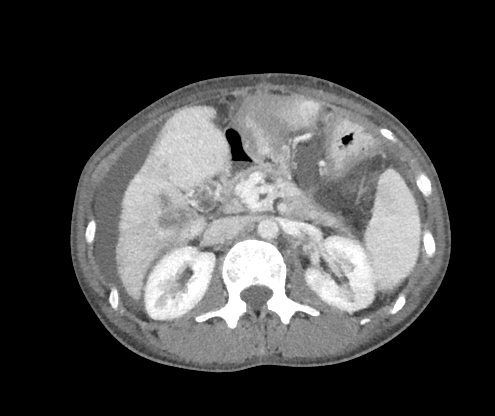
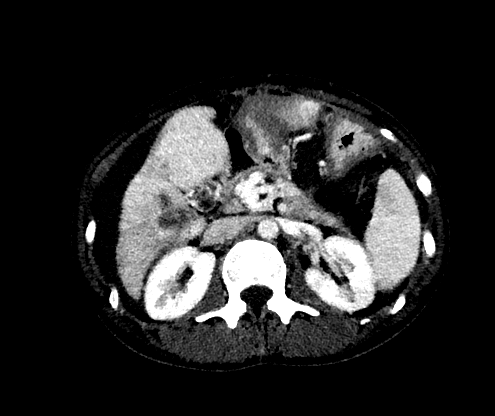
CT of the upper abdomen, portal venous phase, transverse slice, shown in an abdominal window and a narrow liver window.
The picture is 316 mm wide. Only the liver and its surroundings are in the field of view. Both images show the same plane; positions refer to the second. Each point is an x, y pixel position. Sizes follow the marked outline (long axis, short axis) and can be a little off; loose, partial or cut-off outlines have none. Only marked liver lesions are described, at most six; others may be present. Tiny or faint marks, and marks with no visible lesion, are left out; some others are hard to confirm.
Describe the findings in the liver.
Ovoid hypoattenuating lesion in the right liver lobe, about 28 by 19 mm.
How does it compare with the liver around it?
It measures about 90 HU against about 155 HU in the liver around it. It enhances unevenly, from about 65 to 130 HU. Its margin is well defined.